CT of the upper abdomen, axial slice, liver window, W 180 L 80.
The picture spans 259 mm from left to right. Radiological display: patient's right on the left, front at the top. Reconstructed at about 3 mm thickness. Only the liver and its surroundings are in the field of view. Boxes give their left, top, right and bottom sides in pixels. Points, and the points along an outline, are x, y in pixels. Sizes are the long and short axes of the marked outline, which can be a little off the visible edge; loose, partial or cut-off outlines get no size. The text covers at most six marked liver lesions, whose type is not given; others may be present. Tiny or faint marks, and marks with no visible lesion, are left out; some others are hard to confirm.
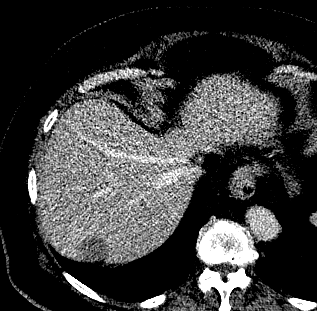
Description: A rounded hypoattenuating lesion is seen in the right lobe, posteriorly, subcapsular; it measures about 2.4 x 2.3 cm on this slice. It is hypoattenuating to the liver parenchyma by about 40 HU (55 versus 95 HU). Location on the image: left=79, top=235, right=107, bottom=261.
Summary: Rounded hypoattenuating lesion, 2.4 cm, in the right lobe.